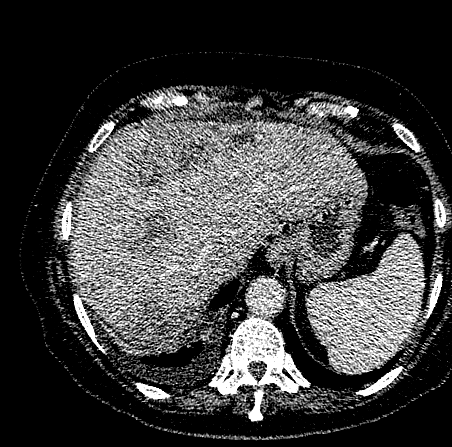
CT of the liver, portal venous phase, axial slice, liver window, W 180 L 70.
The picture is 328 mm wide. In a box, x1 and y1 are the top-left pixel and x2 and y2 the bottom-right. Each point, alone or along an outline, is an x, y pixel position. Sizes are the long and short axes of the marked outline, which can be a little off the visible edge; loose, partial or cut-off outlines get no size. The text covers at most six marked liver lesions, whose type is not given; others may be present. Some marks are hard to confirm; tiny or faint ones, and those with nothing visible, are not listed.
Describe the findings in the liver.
This slice shows four marked areas, which belong to three liver lesions. (1a) Large slightly hypoattenuating part, in the liver, at (165, 157). (2) Hypoattenuating mass lesion, mostly in the right hepatic lobe, at (151, 234). (3) Mildly hypoattenuating mass, in the right liver lobe, toward the back, at (148, 314). (1b) 19 x 11 mm ovoid hypoattenuating part in the left hepatic lobe, within x1=229 y1=130 x2=254 y2=146.
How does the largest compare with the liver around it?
Part 1a measures about 70 HU against about 85 HU in the liver around it.